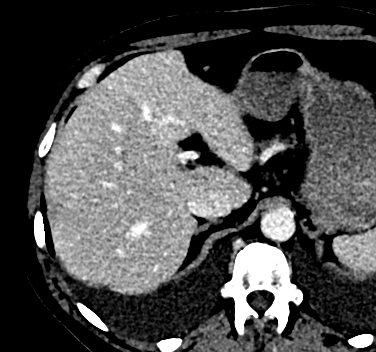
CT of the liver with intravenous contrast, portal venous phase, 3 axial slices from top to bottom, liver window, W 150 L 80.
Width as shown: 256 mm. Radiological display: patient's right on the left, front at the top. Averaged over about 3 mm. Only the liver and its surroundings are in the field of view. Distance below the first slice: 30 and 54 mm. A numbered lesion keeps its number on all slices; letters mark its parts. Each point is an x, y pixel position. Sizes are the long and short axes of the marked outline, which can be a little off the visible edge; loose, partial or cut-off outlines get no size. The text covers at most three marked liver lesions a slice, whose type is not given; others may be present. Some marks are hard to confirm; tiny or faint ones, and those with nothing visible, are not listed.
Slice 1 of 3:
No marked lesion here.
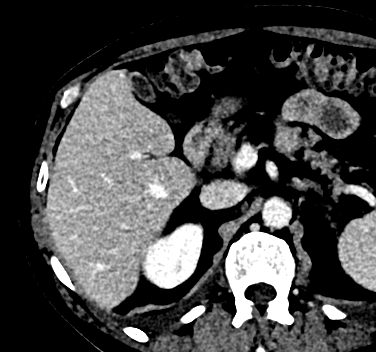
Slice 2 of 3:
No marked lesion here.
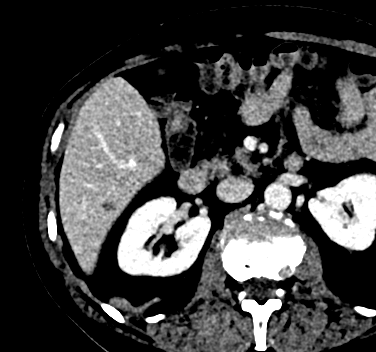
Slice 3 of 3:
(1) Hypoattenuating, poorly enhancing lesion in the right liver lobe, about 1.0 x 0.8 cm. It is hypoattenuating to the liver parenchyma by about 40 HU (60 versus 100 HU). Position: (108, 206).
Conclusion: These slices show one marked liver lesion in the right lobe. It spans 10 mm transverse, 8 mm anteroposterior and 8 mm craniocaudal, volume about 0.32 mL.